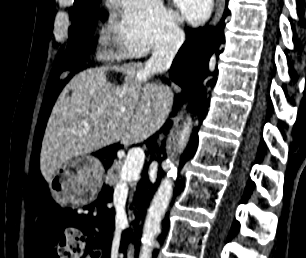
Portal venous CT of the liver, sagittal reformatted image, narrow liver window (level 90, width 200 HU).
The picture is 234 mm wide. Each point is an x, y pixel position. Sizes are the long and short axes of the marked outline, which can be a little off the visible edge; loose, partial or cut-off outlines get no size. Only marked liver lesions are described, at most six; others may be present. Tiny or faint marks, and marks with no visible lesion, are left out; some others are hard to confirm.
Description: This plane shows two marked liver lesions. (1) 16 by 13 mm hypoattenuating lesion in the left liver lobe, at (116, 78). (2) 6 by 4 mm hypoattenuating lesion in the left liver lobe, at (70, 91). At this size, lesion 2 is too small to characterize. Lesion 1 is hypoattenuating to the liver parenchyma by about 90 HU (15 versus 105 HU). Its margin is well defined.
Summary: Two liver lesions in the left lobe, the largest 1.6 cm on this plane.